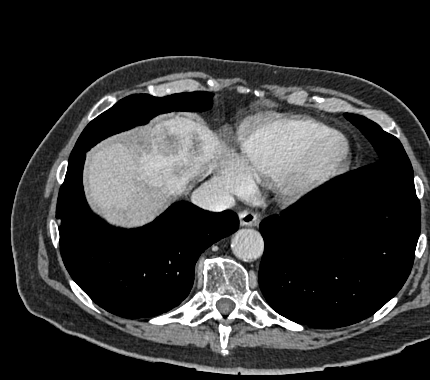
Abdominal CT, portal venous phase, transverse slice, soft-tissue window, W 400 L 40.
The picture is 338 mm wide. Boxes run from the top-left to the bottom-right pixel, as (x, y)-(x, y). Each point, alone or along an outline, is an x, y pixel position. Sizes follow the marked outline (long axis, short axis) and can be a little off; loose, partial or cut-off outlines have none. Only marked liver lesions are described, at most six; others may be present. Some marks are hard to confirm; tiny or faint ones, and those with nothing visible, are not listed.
Findings: Large hyperattenuating lesion in the liver. This slice passes near its upper end. It is hyperattenuating to the liver parenchyma by about 35 HU (125 versus 90 HU). It enhances unevenly, from about 70 to 150 HU. Location on the image: (179, 145).
Conclusion: Large hyperattenuating lesion in the liver on this slice.